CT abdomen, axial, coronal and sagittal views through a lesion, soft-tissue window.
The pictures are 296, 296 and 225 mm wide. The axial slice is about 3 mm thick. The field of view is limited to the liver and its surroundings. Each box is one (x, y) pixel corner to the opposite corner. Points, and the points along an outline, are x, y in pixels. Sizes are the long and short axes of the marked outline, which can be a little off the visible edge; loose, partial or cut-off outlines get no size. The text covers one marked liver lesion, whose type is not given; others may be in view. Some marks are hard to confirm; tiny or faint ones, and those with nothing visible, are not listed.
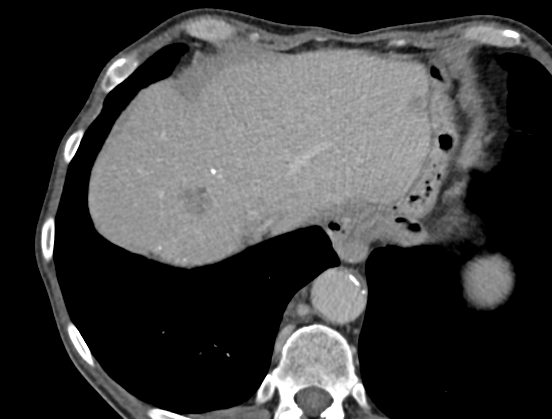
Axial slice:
Rounded hypoattenuating focal lesion in the liver, about 1.7 x 1.6 cm. Its attenuation is about 70 HU; the adjacent liver is about 100 HU. Outline: 196,187 204,188 210,199 210,206 201,215 190,213 186,209 181,197 185,189.
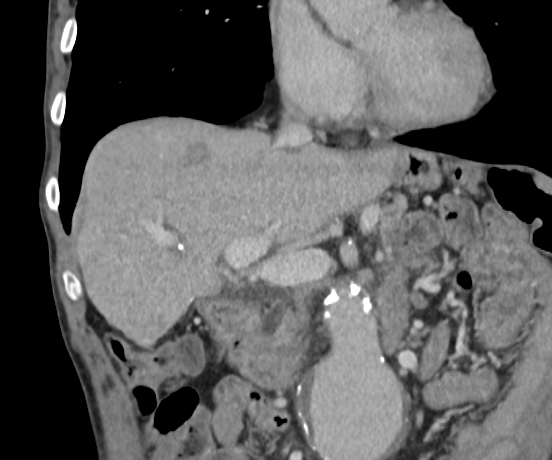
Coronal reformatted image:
1.7 x 1.5 cm. Outline: 195,142 202,142 207,145 210,159 204,167 184,167 182,156 188,145.
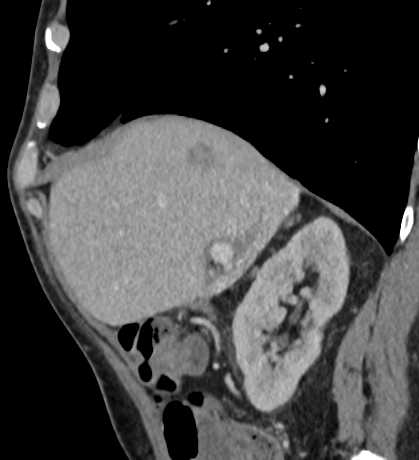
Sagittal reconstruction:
1.6 x 1.4 cm. Its edge follows 197,142 206,143 211,147 215,156 215,163 212,167 193,167 187,161 187,153 190,147.
Conclusion: The lesion has a longest axial diameter of 17 mm over all slices, spans 15 mm from top to bottom and holds about 1.9 mL.